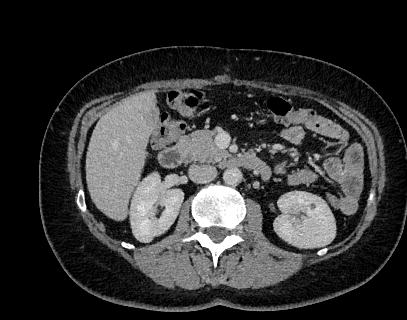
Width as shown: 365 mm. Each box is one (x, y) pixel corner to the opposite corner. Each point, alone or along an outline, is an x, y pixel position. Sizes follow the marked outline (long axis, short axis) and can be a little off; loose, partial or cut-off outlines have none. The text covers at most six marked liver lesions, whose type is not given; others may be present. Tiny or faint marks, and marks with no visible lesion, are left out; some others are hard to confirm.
Liver CT with intravenous contrast, portal venous phase, axial image, soft-tissue window.
{"findings": "A hypoattenuating focal lesion is seen in the liver, subcapsular; it measures about 15 x 9 mm on this slice.", "appearance": "Its attenuation is about 65 HU; the adjacent liver is about 90 HU.", "position": "Its outline runs through 150,109 155,109 157,111 155,121 152,124 147,123 147,113.", "impression": "Hypoattenuating focal lesion in the liver, 1.5 cm on this slice."}